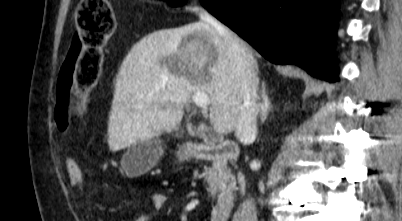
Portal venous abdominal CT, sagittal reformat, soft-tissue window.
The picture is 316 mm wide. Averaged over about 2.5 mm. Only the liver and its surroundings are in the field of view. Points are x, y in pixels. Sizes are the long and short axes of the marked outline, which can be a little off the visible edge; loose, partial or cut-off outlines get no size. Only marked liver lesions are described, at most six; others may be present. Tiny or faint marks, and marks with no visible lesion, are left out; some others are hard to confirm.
On this image: There is a hypoattenuating lesion in the liver, measuring about 4.7 x 4.4 cm. Its attenuation is about 65 HU; the adjacent liver is about 130 HU. It enhances only in part, measuring from about 35 to 100 HU. Its margin is well defined.
Conclusion: Hypoattenuating lesion, 4.7 cm, in the liver.